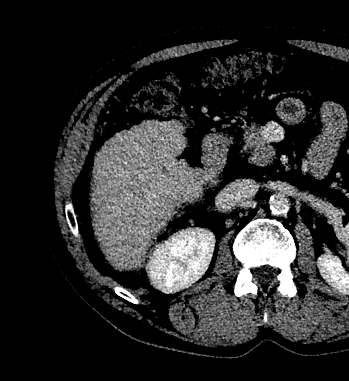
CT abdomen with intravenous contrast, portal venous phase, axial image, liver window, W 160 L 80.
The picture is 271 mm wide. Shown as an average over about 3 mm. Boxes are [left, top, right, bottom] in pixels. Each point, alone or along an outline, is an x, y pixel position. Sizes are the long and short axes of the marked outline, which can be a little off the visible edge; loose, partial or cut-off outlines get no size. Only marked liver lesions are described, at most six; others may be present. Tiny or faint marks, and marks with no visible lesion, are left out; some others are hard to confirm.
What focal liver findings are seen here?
No marked lesion here.